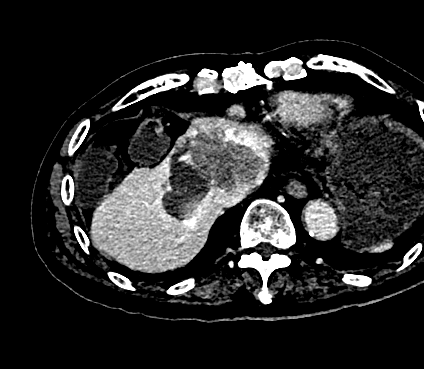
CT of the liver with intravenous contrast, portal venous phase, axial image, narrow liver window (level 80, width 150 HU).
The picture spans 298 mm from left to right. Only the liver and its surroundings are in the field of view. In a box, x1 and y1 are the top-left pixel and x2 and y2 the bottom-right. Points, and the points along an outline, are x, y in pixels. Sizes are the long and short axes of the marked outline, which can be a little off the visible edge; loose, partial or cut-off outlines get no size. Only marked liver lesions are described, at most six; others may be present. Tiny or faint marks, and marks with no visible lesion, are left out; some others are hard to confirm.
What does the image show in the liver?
There is a large hypoattenuating mass lesion mainly in the right lobe.
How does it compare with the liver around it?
It is hypoattenuating to the liver parenchyma by about 55 HU (60 versus 115 HU). It is partially enhancing, ranging from about 25 to 115 HU.
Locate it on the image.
Position: (210, 156).